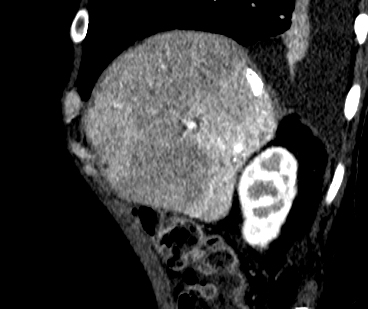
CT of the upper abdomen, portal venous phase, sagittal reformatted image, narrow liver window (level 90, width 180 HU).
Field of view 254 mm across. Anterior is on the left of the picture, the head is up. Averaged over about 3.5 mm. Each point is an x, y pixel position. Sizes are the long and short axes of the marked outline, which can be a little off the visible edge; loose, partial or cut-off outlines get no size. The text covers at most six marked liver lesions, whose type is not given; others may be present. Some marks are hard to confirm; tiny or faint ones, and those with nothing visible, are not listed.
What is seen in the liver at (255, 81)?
Hyperattenuating lesion in the right liver lobe.
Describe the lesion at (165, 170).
Large hypoattenuating lesion in the right lobe. Its attenuation is about 90 HU; the adjacent liver is about 110 HU.